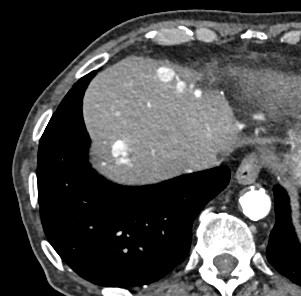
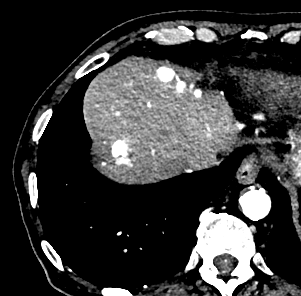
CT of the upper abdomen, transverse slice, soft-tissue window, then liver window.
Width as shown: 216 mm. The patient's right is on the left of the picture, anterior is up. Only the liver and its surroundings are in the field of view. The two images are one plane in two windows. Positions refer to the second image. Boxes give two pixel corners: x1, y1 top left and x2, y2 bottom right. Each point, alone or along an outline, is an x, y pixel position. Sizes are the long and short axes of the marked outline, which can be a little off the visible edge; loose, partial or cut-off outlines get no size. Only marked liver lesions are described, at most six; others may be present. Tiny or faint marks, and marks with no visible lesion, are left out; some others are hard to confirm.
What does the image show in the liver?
This slice shows four marked areas, which belong to three liver lesions. (1) Hyperattenuating lesion, 19 x 13 mm, in the right hepatic lobe, outline 116,141 121,141 123,144 127,145 128,149 126,155 130,160 128,164 123,165 115,162 115,157 111,153 111,147. (2a) 13 x 11 mm round hyperattenuating part in the liver, outline 160,68 172,69 174,73 173,76 164,82 159,80 158,70. (3) Hyperattenuating focal lesion, 8 mm, in the left lobe, outline 195,89 202,90 203,93 201,97 197,98 193,96 193,91. (2b) Hyperattenuating part, 8 mm, in the liver, outline 179,82 185,83 186,86 184,90 181,91 177,89 177,84.
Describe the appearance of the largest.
Lesion 1 is hyperattenuating to the liver parenchyma by about 135 HU (200 versus 65 HU).